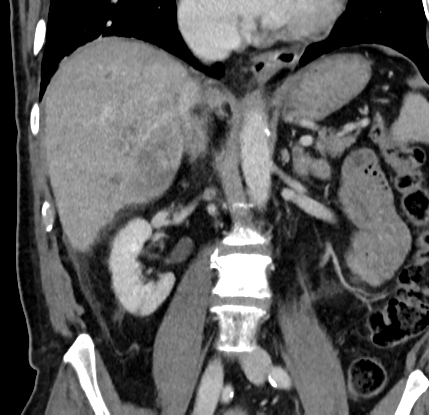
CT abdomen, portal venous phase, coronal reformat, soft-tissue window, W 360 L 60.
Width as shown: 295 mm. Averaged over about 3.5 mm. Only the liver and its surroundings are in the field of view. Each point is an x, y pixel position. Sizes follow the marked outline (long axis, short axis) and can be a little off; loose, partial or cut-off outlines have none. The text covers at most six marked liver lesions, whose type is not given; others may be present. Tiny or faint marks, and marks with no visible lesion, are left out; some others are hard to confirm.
Description: Three focal liver lesions are marked on this plane. (1) 54 x 30 mm ovoid hypoattenuating mass in the right liver lobe, subcapsular, at (155, 162). (2) Hypoattenuating focal lesion, 8 mm, in the right liver lobe, at (115, 180). (3) 3 mm hypoattenuating lesion in the right liver lobe, at (108, 74). At this size, lesions 2 and 3 are too small to characterize. Lesion 1 is hypoattenuating to the liver parenchyma by about 25 HU (65 versus 90 HU).
Conclusion: Three liver lesions in the right lobe, the largest 5.4 cm on this plane. All are hypoattenuating to the liver.